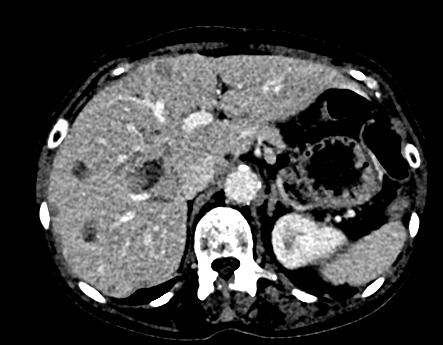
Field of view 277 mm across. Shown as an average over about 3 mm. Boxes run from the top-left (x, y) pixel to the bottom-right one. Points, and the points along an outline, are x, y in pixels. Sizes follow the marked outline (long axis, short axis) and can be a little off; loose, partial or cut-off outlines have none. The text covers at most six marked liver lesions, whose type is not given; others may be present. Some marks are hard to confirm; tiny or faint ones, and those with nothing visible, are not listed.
CT of the liver with intravenous contrast, portal venous phase, transverse slice, liver window, W 150 L 90.
On this image: Five focal liver lesions are marked on this slice. (1) Oval hypoattenuating lesion, 26 by 17 mm, mostly in the right hepatic lobe, within (129, 158) to (165, 191). (2) 12 by 10 mm hypoattenuating lesion in the right hepatic lobe, posteriorly, within (82, 223) to (97, 241). (3) 11 by 10 mm round hypoattenuating, poorly enhancing focal lesion in the right lobe, within (72, 162) to (88, 178). (4) 10 by 8 mm faintly hypoattenuating focal lesion in the liver, within (156, 63) to (171, 76). (5) Hypoattenuating focal lesion, 4 mm, in the liver, within (225, 155) to (230, 159). At this size, lesion 5 is too small to characterize. Lesion 1's attenuation is about 55 HU; the adjacent liver is about 100 HU. It enhances only in part, measuring from about 30 to 85 HU.
IMPRESSION: Five liver lesions, the largest 2.6 cm on this slice. All are hypoattenuating to the liver.